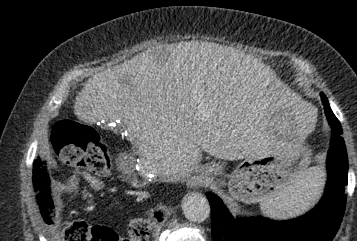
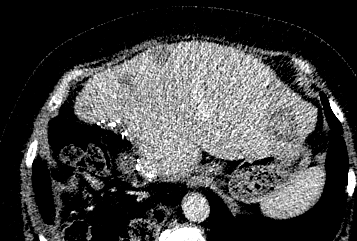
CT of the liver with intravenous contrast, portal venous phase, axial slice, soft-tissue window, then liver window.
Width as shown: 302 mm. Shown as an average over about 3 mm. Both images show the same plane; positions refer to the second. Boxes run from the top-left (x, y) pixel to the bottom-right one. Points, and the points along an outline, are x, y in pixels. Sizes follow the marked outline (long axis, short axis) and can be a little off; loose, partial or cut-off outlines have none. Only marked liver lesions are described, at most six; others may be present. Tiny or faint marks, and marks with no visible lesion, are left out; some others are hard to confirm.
FINDINGS: Three marked liver lesions are seen on this slice. (1) 32 by 27 mm rounded hypoattenuating lesion in the liver, within (267, 107) to (298, 142). (2) 19 by 18 mm rounded hypoattenuating focal lesion in the liver, within (149, 44) to (170, 64). (3) 18 by 15 mm round hypoattenuating focal lesion in the liver, within (118, 73) to (137, 91). Lesion 1's attenuation is about 65 HU; the adjacent liver is about 85 HU.
Conclusion: Multiple liver lesions, up to 3.2 cm here. All are hypoattenuating to the liver.